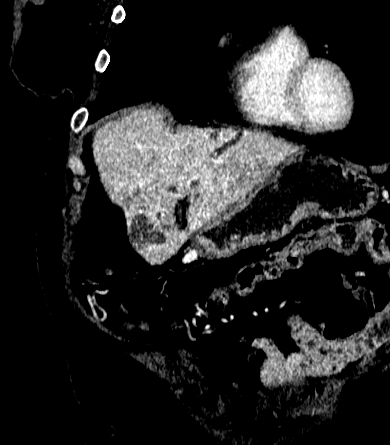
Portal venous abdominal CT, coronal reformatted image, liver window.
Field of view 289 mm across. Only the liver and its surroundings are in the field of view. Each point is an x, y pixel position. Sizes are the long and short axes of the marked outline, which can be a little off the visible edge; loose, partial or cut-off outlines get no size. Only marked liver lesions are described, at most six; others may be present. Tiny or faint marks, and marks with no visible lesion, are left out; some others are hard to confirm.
FINDINGS: At least three marked liver lesions are seen on this plane. (1) Hypoattenuating mass lesion, 3.0 x 2.5 cm, in the right hepatic lobe, subcapsular, at (144, 231). (2) Hypoattenuating lesion, in the liver, at (214, 135). (3) Hypoattenuating lesion, 0.6 cm, in the liver, at (172, 188). Lesion 3 is too small to characterize. Lesion 1 is hypoattenuating to the liver parenchyma by about 60 HU (50 versus 110 HU). It enhances only in part, measuring from about 30 to 100 HU. Its margin is well defined.
Summary: Multiple liver lesions, up to 3.0 cm here. All are hypoattenuating to the liver.